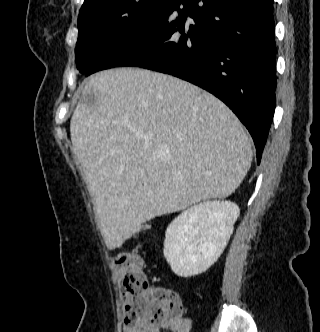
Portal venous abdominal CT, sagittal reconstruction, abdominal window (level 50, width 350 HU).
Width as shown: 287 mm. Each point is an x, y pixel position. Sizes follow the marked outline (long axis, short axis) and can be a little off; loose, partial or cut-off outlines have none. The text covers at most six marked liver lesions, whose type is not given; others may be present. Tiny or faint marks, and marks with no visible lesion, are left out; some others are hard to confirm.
- Findings: This plane shows a poorly enhancing, hypoattenuating focal lesion in the liver, about 2.0 x 1.6 cm.
- Appearance: It measures about 55 HU against about 95 HU in the liver around it.
- Impression: Poorly enhancing, hypoattenuating focal lesion in the liver, up to 2.0 cm here.